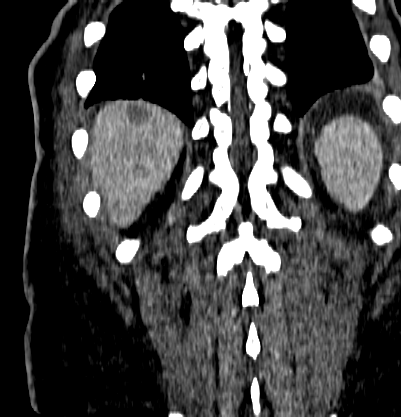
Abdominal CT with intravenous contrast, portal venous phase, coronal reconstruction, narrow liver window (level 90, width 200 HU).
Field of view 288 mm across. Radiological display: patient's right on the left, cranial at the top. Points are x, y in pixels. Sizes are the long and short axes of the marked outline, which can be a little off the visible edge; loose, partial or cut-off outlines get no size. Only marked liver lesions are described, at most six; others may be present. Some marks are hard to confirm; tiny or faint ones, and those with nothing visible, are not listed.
{"findings": "This plane shows a hypoattenuating lesion in the right hepatic lobe, about 17 by 16 mm.", "appearance": "Its attenuation is about 60 HU; the adjacent liver is about 100 HU.", "impression": "Hypoattenuating lesion in the right hepatic lobe, up to 1.7 cm here."}